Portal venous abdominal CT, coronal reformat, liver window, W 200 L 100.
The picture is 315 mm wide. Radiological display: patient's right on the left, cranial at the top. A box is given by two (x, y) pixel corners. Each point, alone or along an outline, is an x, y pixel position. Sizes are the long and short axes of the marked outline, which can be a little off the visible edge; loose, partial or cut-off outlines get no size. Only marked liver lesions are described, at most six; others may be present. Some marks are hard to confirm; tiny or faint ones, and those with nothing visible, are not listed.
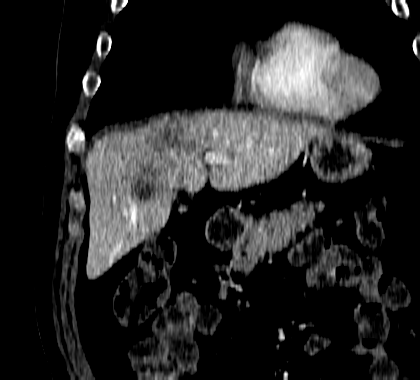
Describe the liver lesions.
Large lobulated hypoattenuating lesion in the liver.
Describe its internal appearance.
It is hypoattenuating to the liver parenchyma by about 25 HU (80 versus 105 HU). It enhances unevenly, from about 45 to 105 HU. Its outline is notched, as when neighboring lesions touch.
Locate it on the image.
Location on the image: (168, 140).